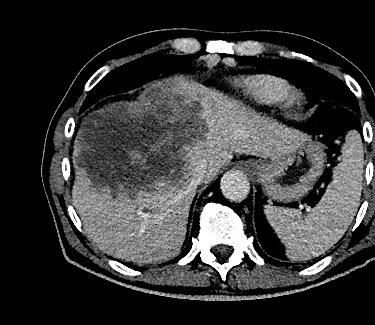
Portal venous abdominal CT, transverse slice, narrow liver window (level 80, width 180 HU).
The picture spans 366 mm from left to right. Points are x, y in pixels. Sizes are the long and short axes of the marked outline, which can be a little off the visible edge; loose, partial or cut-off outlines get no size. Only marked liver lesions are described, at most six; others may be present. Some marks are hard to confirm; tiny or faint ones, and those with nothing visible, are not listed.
On this image: Poorly enhancing, hypoattenuating lesion mostly in the right hepatic lobe, about 136 by 100 mm. It is hypoattenuating to the liver parenchyma by about 50 HU (40 versus 90 HU).
Impression: Poorly enhancing, hypoattenuating lesion mostly in the right hepatic lobe, 13.6 cm on this slice.